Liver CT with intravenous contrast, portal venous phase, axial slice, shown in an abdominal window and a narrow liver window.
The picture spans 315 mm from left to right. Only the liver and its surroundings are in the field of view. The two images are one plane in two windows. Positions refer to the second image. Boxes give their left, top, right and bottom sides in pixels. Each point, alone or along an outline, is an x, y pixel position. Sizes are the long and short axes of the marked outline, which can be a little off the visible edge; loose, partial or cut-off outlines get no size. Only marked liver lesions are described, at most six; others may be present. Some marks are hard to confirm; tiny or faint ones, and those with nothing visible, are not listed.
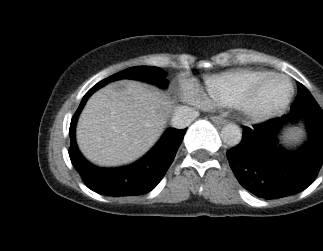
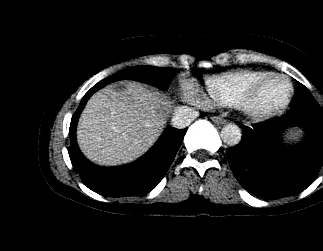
{"findings": "Oval hypoattenuating, poorly enhancing lesion in the right lobe, anteriorly, subcapsular, about 1.4 x 1.0 cm.", "appearance": "Its attenuation is about 50 HU; the adjacent liver is about 90 HU.", "position": "Its outline runs through (118, 83) (123, 83) (126, 86) (126, 89) (123, 92) (117, 92) (113, 89) (113, 87).", "impression": "Oval hypoattenuating, poorly enhancing lesion in the right lobe, 1.4 cm on this slice."}